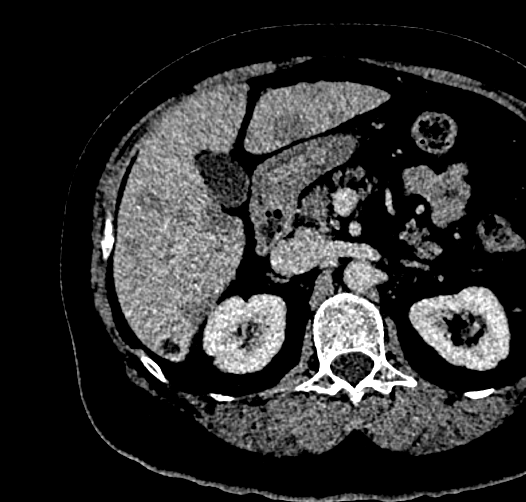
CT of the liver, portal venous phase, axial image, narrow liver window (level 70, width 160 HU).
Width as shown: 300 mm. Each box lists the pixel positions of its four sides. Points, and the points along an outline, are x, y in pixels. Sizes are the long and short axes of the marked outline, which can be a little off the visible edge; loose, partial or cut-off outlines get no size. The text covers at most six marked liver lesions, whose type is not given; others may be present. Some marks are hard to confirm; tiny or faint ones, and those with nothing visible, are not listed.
On this image: At least six marked liver lesions are seen on this slice. (1) Large hypoattenuating lesion, in the right hepatic lobe, at (212, 217). (2) Slightly hypoattenuating focal lesion, 22 x 18 mm, mainly in the left lobe, within left=273, top=108, right=308, bottom=141. (3) Round hypoattenuating lesion, 15 x 14 mm, in the right lobe, within left=179, top=301, right=204, bottom=325. (4) Slightly hypoattenuating lesion in the left hepatic lobe, subcapsular, at (315, 92). (5) Hypoattenuating lesion in the right liver lobe, at (132, 246). (6) 11 x 10 mm hypoattenuating lesion in the right lobe, within left=161, top=339, right=180, bottom=355. Lesion 1 measures about 60 HU against about 80 HU in the liver around it. It could be a cluster of lesions or two adjacent lesions that have merged.
IMPRESSION: Multiple liver lesions in both lobes. All are hypoattenuating to the liver.